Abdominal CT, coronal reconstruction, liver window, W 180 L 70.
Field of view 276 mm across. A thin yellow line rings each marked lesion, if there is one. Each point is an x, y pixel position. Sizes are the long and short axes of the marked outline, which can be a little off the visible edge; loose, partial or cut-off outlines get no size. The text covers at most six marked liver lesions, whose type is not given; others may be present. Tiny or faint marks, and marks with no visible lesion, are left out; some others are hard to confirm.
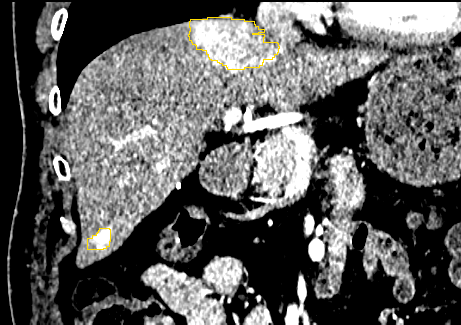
{"findings": "Two focal liver lesions are marked on this plane. (1) 5.5 x 3.0 cm hyperattenuating lesion in the liver, subcapsular, at (231, 42). (2) 1.7 x 1.0 cm oval hyperattenuating focal lesion in the right hepatic lobe, at (102, 239).", "appearance": "Lesion 1's attenuation is about 140 HU; the adjacent liver is about 95 HU. Its attenuation is heterogeneous.", "impression": "Multiple liver lesions, up to 5.5 cm here."}